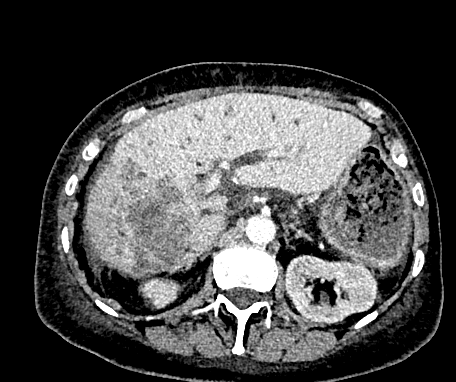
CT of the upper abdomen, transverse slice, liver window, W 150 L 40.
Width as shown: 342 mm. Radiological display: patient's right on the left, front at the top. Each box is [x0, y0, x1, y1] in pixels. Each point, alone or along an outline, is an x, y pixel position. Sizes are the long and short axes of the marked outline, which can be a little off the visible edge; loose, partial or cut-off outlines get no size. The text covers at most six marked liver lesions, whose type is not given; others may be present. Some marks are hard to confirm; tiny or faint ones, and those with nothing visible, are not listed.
On this image: This slice shows a large hypoattenuating lesion mainly in the right lobe. Its attenuation is about 50 HU; the adjacent liver is about 70 HU. It could be a cluster of lesions or two adjacent lesions that have merged. Location on the image: (158, 217).
Summary: Large hypoattenuating lesion mainly in the right lobe on this slice.